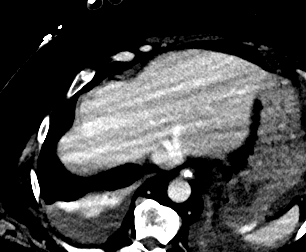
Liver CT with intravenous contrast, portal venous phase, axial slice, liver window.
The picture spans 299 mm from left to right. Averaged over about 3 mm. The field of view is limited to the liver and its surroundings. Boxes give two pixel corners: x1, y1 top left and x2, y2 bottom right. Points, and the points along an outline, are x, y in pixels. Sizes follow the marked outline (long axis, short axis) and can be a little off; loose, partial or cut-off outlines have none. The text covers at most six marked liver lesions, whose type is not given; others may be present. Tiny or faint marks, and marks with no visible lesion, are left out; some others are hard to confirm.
Description: Hypoattenuating focal lesion in the liver. It is hypoattenuating to the liver parenchyma by about 25 HU (100 versus 125 HU). Location on the image: (92, 97).
Summary: Hypoattenuating focal lesion in the liver.